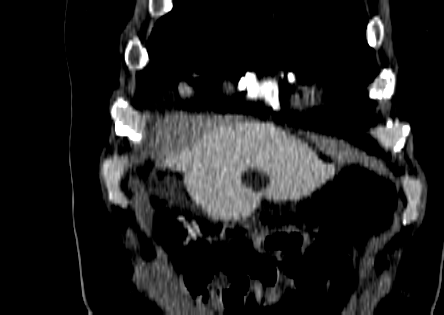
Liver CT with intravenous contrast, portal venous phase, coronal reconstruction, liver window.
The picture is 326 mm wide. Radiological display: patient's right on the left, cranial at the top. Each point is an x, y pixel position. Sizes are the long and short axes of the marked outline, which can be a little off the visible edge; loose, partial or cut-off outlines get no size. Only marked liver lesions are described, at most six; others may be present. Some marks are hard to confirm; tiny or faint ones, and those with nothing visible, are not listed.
Description: This plane shows a hypoattenuating lesion in the left lobe, about 21 x 18 mm. It measures about 20 HU against about 105 HU in the liver around it. It is well defined.
Summary: Hypoattenuating lesion, 2.1 cm, in the left lobe.